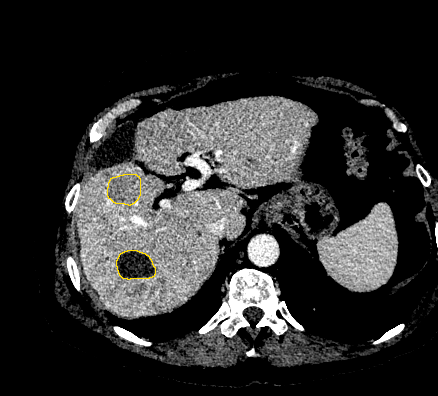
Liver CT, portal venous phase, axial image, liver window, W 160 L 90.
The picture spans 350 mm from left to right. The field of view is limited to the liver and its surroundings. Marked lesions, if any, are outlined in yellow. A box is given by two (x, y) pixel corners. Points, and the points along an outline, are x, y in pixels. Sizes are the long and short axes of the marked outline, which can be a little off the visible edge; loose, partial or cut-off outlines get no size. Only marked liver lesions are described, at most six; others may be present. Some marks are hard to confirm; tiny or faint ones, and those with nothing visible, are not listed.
Findings: This slice shows two marked liver lesions. (1) Oval hypoattenuating lesion, 3.2 x 2.3 cm, in the right hepatic lobe, toward the back, at (132, 264). (2) 2.8 x 2.5 cm round slightly hypoattenuating lesion in the right liver lobe, at (125, 189). Lesion 1's attenuation is about 25 HU; the adjacent liver is about 105 HU. It is well defined.
Summary: Multiple liver lesions in the right lobe, up to 3.2 cm here.